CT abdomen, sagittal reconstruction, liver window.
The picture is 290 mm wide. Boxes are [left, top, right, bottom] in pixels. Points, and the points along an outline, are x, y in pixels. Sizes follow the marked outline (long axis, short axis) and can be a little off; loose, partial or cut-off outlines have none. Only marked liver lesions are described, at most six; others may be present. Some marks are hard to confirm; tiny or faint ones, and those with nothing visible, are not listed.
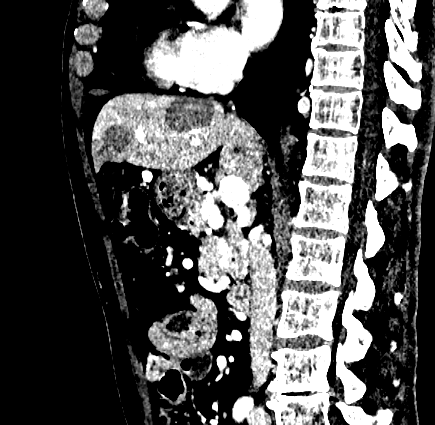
- Findings: Two marked liver lesions are seen on this plane. (1) 3.3 x 2.5 cm oval hypoattenuating lesion in the left lobe, subcapsular, outline 178,96 191,96 192,98 202,98 210,101 213,107 213,113 210,121 201,127 193,128 192,130 185,131 184,133 171,130 165,119 166,108 170,102. (2) 2.4 x 2.0 cm hypoattenuating lesion in the left liver lobe, outline 112,125 125,126 130,131 131,139 129,145 124,151 111,155 101,151 100,138 104,129.
- Appearance: Lesion 1's attenuation is about 95 HU; the adjacent liver is about 145 HU.
- Impression: Multiple liver lesions in the left lobe, up to 3.3 cm here.